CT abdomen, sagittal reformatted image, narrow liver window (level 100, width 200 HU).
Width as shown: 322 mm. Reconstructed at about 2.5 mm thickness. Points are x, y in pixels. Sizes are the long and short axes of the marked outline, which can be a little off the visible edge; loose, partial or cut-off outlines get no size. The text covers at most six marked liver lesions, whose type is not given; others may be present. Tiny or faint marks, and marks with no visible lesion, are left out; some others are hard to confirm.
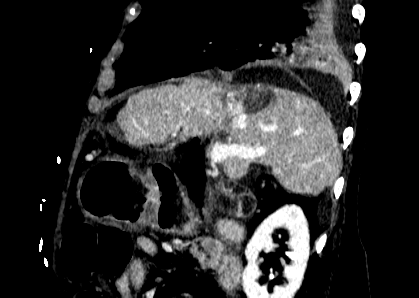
- Findings: Hypoattenuating lesion in the right hepatic lobe.
- Appearance: Its attenuation is about 60 HU; the adjacent liver is about 115 HU. It is heterogeneous, ranging from about 35 to 100 HU.
- Position: It lies at (254, 97).
- Impression: Hypoattenuating lesion in the right hepatic lobe on this plane.